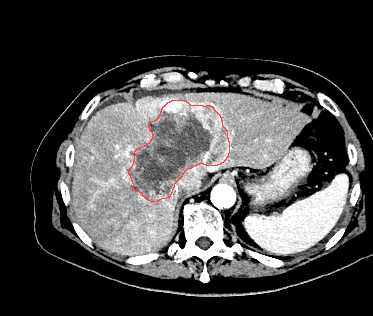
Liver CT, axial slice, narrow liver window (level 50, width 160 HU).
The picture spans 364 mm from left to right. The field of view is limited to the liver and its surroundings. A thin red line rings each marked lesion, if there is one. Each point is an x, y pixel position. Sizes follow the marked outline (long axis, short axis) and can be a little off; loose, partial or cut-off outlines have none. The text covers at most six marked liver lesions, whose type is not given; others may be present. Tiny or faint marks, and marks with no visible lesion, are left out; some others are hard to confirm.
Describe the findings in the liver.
This slice shows a lobulated hypoattenuating lesion in the liver, about 110 x 78 mm overall.
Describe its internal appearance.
Its attenuation is about 50 HU; the adjacent liver is about 85 HU. It is heterogeneous, ranging from about 25 to 110 HU. It could be a cluster of lesions or two adjacent lesions that have merged.